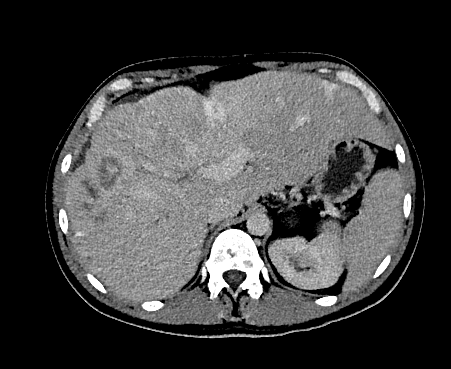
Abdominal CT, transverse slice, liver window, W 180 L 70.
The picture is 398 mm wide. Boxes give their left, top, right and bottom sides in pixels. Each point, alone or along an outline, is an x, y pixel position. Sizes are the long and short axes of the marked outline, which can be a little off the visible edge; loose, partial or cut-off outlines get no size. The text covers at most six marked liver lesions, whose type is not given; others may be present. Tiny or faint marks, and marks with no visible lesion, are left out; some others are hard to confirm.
Description: A large heterogeneous lesion is seen in the right hepatic lobe. It is larger on the slices above. It lies at (102, 178).
Summary: Large heterogeneous lesion in the right hepatic lobe on this slice.